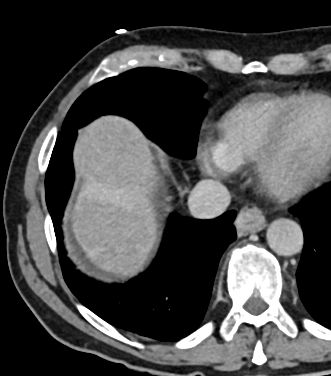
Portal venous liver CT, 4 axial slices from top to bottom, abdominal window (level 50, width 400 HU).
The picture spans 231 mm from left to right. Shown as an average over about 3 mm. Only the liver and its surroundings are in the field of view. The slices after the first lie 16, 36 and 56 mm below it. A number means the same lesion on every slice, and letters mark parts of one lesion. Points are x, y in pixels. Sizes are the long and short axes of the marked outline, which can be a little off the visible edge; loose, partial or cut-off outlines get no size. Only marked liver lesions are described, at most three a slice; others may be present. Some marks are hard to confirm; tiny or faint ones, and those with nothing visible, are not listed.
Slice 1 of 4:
This slice shows two marked areas that join into one lesion outside it. (1a) 64 by 54 mm rounded nearly isoattenuating part in the right hepatic lobe, at (115, 238). (1b) Round nearly isoattenuating part, 56 by 52 mm, in the right hepatic lobe, at (114, 155). Part 1a measures about 95 HU against about 100 HU in the liver around it.
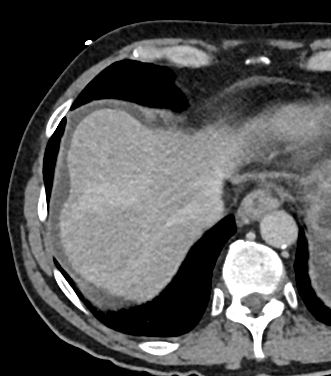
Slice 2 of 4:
(1) There is a heterogeneously enhancing lesion in the right lobe, measuring about 60 by 47 mm. Location on the image: (115, 240).
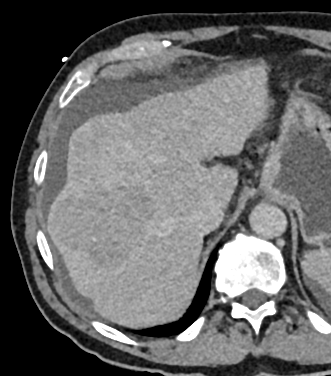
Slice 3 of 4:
(1) Oval faintly hypoattenuating lesion in the right liver lobe, about 73 by 54 mm. Its attenuation is about 90 HU; the adjacent liver is about 105 HU.
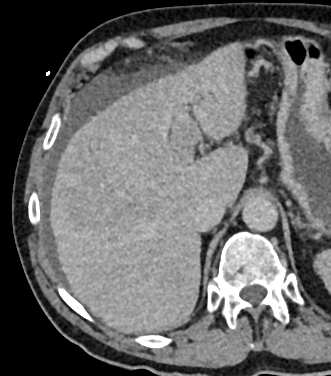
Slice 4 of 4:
(1) Large faintly hypoattenuating mass lesion in the right liver lobe. It measures about 90 HU against about 105 HU in the liver around it. Position: (89, 206).
Conclusion: Marked liver lesions in the right lobe, with areas that join one another between slices.